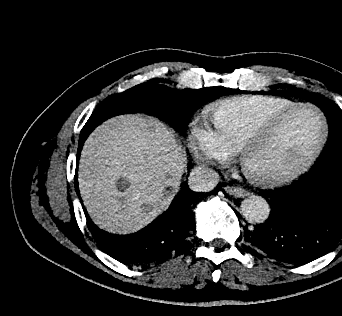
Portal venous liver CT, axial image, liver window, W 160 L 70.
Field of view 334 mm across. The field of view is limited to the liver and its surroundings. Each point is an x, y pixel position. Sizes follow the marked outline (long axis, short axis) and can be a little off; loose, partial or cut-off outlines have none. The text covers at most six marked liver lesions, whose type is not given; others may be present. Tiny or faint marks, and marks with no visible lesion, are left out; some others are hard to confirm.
FINDINGS: At least three marked liver lesions are seen on this slice. (1) Hypoattenuating, poorly enhancing focal lesion, 15 x 14 mm, in the right liver lobe, at (122, 184). (2) 12 x 10 mm round hypoattenuating focal lesion in the right liver lobe, at (168, 191). (3) 11 x 9 mm hypoattenuating lesion in the right lobe, at (146, 208). Lesion 1 is hypoattenuating to the liver parenchyma by about 35 HU (50 versus 85 HU).
Impression: Multiple liver lesions in the right lobe, up to 1.5 cm here. All are hypoattenuating to the liver.